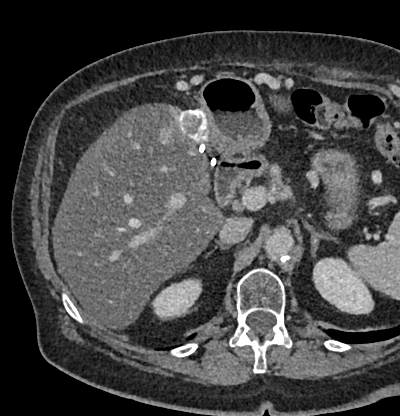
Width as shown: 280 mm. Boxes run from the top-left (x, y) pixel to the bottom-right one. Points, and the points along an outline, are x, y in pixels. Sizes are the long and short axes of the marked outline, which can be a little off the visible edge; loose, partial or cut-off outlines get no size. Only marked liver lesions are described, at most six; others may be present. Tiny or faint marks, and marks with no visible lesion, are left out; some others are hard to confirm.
CT abdomen, axial image, soft-tissue window, W 400 L 50.
- Findings: This slice shows a hyperattenuating lesion in the liver.
- Position: (194, 125).
- Impression: Hyperattenuating lesion in the liver.